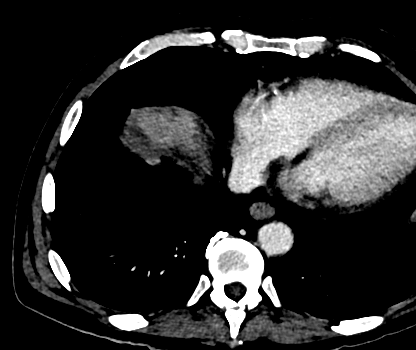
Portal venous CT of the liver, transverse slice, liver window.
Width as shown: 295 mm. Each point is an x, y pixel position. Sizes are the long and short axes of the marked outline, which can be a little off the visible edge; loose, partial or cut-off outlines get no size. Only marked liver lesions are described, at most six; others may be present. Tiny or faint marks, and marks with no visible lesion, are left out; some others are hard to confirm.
Description: There is a lesion in the liver, abutting the liver capsule. This slice passes near its upper end. It lies at (183, 152).
Summary: Lesion in the liver.